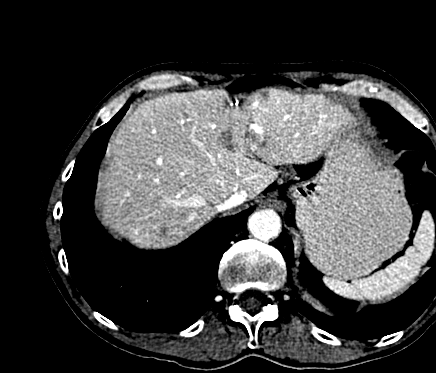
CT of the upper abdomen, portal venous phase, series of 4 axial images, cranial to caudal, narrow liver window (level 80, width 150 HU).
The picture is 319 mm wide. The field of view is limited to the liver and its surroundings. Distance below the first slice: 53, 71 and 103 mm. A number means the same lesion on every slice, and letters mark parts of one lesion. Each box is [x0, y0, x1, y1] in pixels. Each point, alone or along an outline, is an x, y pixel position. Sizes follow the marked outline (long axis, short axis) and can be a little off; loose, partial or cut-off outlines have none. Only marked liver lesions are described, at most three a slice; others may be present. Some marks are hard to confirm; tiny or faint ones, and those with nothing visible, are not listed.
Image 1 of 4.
This slice shows four marked liver lesions. (1) Ovoid hypoattenuating focal lesion, 15 by 10 mm, in the left liver lobe, within [220, 132, 236, 150]. (2) 8 mm hypoattenuating focal lesion in the left liver lobe, within [260, 90, 268, 99]. (3) 6 mm hypoattenuating lesion in the right lobe, within [160, 226, 167, 233]. At this size, lesions 2 and 3 are too small to characterize. Lesion 1 measures about 75 HU against about 105 HU in the liver around it.
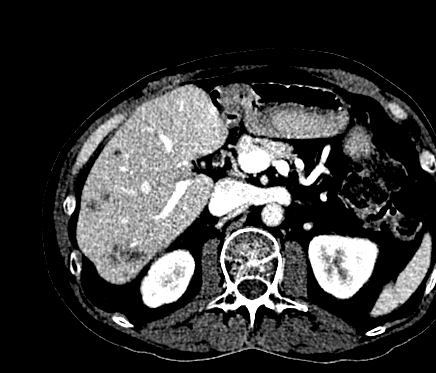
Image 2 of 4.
Four marked liver lesions are seen on this slice. (4) Hypoattenuating lesion, 25 by 11 mm, in the right lobe, within [110, 246, 143, 261]. (5) Hypoattenuating lesion, 9 mm, in the right liver lobe, within [86, 200, 98, 210]. (6) Hypoattenuating focal lesion, 7 mm, in the right lobe, within [101, 193, 109, 200]. At this size, lesions 5 and 6 are too small to characterize. Lesion 4 measures about 65 HU against about 105 HU in the liver around it.
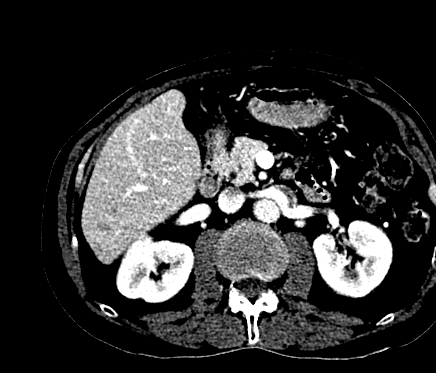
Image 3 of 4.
(7) Hypoattenuating lesion in the right liver lobe. This slice passes near its upper end. It lies at (106, 228).
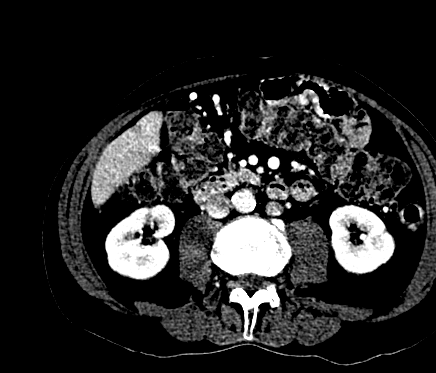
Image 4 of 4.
(8) A hypoattenuating lesion is seen in the right liver lobe, subcapsular; it measures about 5 mm on this slice. At this size it is too small to characterize. It lies within [135, 125, 140, 130].
IMPRESSION: The scan holds more than 15 marked liver lesions in both lobes. The largest is 2.6 x 1.2 x 1.2 cm in extent (transverse x anteroposterior x craniocaudal), about 1.7 mL.